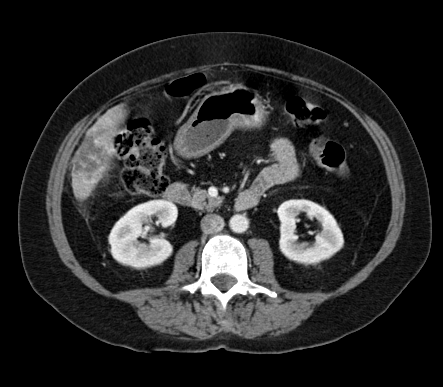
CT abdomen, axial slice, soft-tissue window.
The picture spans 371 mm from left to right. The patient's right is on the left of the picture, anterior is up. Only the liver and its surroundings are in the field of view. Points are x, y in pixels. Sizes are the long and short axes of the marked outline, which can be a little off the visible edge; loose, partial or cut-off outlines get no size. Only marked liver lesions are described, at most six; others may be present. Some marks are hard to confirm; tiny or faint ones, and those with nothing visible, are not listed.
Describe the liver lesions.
A mass lesion is seen in the right hepatic lobe. This slice passes near its lower end.
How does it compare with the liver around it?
It is heterogeneous, ranging from about 25 to 105 HU.
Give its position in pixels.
It lies at (90, 161).